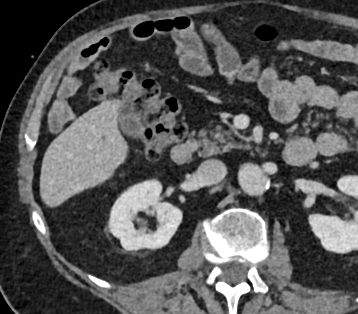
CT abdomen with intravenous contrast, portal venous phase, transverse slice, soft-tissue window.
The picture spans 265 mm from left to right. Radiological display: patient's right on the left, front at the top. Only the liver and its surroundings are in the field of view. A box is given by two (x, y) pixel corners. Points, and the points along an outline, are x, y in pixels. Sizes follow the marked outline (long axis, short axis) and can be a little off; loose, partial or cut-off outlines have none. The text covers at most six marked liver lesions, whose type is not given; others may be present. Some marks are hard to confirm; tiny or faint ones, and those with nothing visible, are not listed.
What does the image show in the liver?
This slice shows a hypoattenuating focal lesion in the right liver lobe, about 0.3 cm. At this size it is too small to characterize.
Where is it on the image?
It lies within (102, 136)-(105, 139).